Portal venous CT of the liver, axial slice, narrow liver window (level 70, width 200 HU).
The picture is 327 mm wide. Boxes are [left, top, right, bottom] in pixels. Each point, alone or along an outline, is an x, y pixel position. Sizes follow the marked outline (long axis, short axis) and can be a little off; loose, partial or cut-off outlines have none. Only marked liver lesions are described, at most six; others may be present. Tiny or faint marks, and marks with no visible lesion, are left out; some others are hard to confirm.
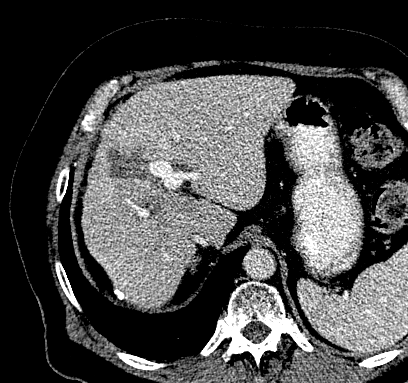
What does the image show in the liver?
There is a round hypoattenuating, poorly enhancing lesion mostly in the right hepatic lobe, measuring about 37 by 32 mm.
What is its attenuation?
It is hypoattenuating to the liver parenchyma by about 40 HU (55 versus 95 HU).
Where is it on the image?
Its bounding box is [106, 145, 147, 178].